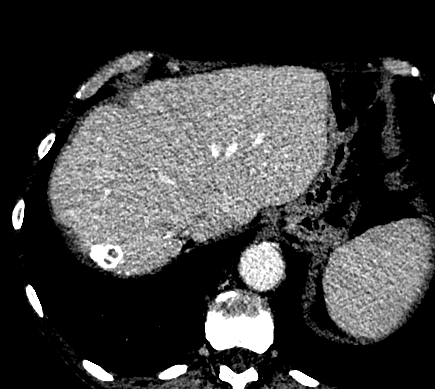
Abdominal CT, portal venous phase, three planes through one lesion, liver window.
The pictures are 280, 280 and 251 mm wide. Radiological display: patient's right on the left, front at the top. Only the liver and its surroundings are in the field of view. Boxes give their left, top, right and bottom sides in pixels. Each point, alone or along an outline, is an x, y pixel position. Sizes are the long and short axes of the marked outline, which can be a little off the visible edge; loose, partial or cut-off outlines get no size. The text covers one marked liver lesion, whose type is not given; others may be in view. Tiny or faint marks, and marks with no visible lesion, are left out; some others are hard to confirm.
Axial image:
A hyperattenuating lesion is seen in the right lobe; it measures about 1.8 x 1.2 cm on this slice. It contains markedly hyperattenuating material (over 500 HU) at (96, 255). Its edge follows (95, 248) (115, 249) (118, 252) (116, 262) (108, 266) (98, 265) (92, 257) (92, 253).
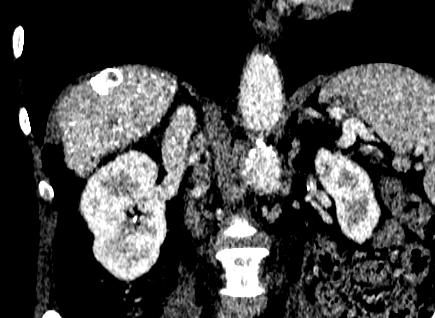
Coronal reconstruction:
1.9 x 1.4 cm. Its outline runs through (107, 68) (112, 68) (118, 74) (117, 83) (105, 92) (95, 91) (92, 84) (94, 74) (99, 71) (106, 70).
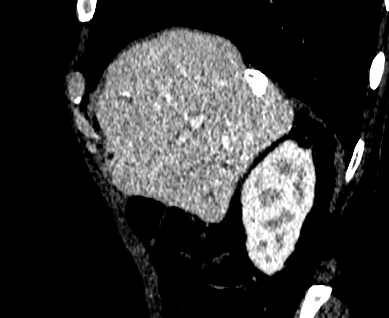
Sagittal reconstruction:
1.5 x 1.2 cm. Its outline runs through (254, 70) (261, 71) (267, 81) (265, 89) (261, 92) (253, 91) (248, 83) (248, 74).
Conclusion: The lesion spans 17 mm transverse, 13 mm anteroposterior and 16 mm craniocaudal, volume about 1.8 mL.